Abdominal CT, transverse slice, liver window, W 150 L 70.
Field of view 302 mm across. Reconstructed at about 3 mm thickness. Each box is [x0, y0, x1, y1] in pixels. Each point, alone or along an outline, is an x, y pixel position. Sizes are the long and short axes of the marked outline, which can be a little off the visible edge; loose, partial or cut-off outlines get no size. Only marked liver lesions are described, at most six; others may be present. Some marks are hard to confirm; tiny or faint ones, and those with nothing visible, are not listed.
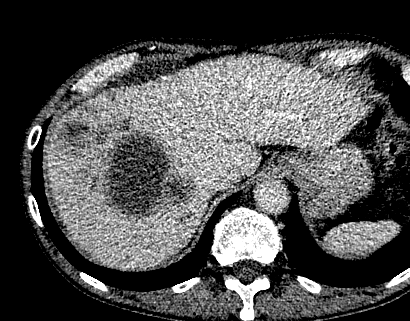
One marked liver lesion appears as two separate parts on this slice. (1a) Hypoattenuating part, 67 x 56 mm, mainly in the right lobe, outline 136,132 154,140 166,155 171,172 191,181 193,187 185,200 180,202 164,201 147,215 130,214 110,203 106,193 104,178 108,169 110,152 123,135. (1b) Lobulated hypoattenuating part, in the right lobe, at (75, 135). Part 1a's attenuation is about 35 HU; the adjacent liver is about 85 HU.